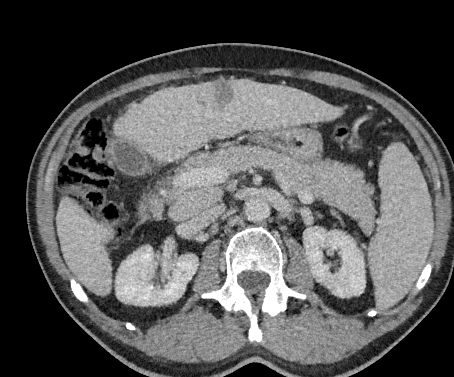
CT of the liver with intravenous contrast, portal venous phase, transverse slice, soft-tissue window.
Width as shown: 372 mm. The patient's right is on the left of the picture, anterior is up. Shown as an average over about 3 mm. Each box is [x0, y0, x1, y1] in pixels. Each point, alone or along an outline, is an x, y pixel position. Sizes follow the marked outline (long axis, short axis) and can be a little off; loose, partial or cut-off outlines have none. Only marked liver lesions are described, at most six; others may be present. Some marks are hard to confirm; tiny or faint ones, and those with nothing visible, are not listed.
A hypoattenuating, poorly enhancing lesion is seen in the left liver lobe. This slice passes near its lower end. It measures about 50 HU against about 105 HU in the liver around it. Its margin is well defined. Location on the image: (224, 94).